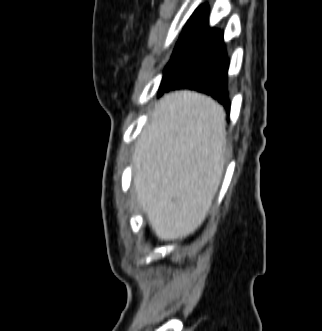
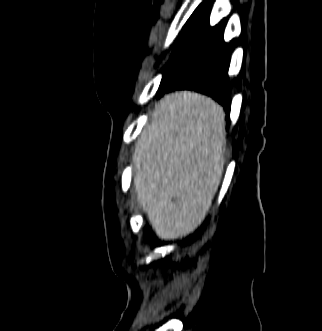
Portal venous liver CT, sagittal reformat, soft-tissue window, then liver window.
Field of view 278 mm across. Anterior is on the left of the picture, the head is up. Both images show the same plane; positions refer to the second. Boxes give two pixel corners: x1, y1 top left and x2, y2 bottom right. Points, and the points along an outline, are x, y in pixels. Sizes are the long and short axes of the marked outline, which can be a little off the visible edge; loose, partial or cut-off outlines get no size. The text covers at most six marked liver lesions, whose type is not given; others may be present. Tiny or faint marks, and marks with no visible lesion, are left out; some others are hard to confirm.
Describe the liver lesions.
This plane shows a hypoattenuating lesion in the right lobe, about 0.8 cm. At this size it is too small to characterize.
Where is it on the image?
It lies within x1=171 y1=197 x2=179 y2=203.